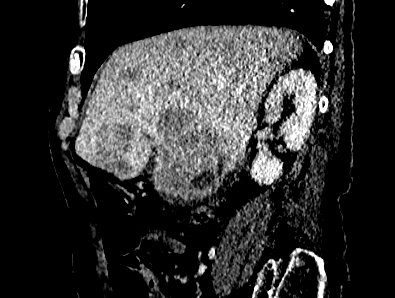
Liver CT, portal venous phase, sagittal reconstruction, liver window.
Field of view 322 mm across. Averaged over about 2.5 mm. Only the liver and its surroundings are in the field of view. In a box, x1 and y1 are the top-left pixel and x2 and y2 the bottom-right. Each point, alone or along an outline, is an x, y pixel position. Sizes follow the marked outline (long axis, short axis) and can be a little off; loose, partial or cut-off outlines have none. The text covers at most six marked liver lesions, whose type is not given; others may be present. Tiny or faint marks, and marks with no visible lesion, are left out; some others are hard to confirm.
On this image: This plane shows at least four marked areas, which belong to at least three liver lesions. (1a) Large hypoattenuating part mostly in the right hepatic lobe, at (189, 173). (1b) Lobulated hypoattenuating part, in the liver, at (175, 122). (2) Hypoattenuating mass in the liver, at (111, 154). (3) 1.7 x 1.1 cm ovoid hypoattenuating lesion in the liver, within x1=119 y1=68 x2=138 y2=80. Part 1a is hypoattenuating to the liver parenchyma by about 30 HU (80 versus 110 HU). It is partially enhancing, ranging from about 30 to 115 HU.
Summary: Multiple liver lesions. All are hypoattenuating to the liver.